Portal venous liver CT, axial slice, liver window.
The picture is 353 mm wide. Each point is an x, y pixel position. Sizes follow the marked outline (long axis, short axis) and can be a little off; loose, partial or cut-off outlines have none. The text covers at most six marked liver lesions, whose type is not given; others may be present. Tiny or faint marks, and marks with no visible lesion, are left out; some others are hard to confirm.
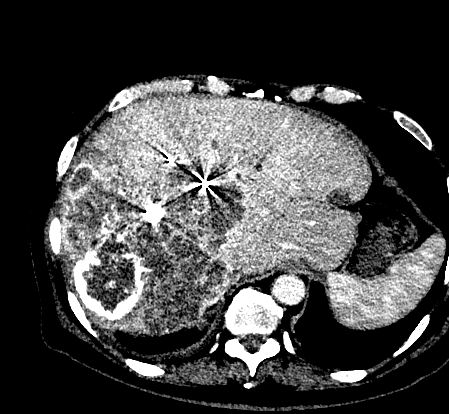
Two marked liver lesions are seen on this slice. (1) Heterogeneous mass mostly in the right hepatic lobe, 152 by 141 mm overall, at (134, 267). (2) 18 by 13 mm ovoid poorly enhancing, hypoattenuating lesion in the left hepatic lobe, at (337, 198). Lesion 1 may consist of adjoining lesions. It contains markedly hyperattenuating material (over 500 HU).